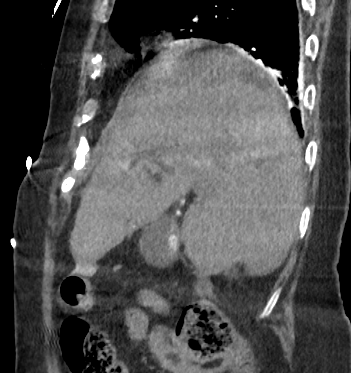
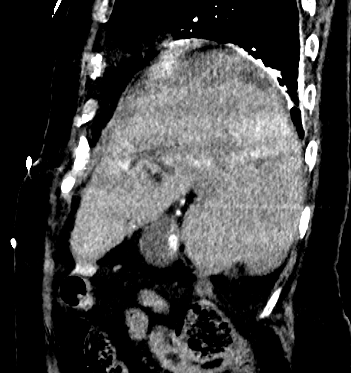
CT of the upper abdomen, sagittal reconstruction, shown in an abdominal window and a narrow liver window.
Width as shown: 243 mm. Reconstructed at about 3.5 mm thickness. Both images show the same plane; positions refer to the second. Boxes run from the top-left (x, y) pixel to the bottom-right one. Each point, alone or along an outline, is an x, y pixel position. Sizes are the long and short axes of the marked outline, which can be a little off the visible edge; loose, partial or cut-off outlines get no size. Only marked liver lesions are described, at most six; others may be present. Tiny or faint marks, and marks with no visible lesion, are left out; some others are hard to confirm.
{"findings": "Hypoattenuating lesion in the right hepatic lobe, posteriorly, about 2.1 x 1.3 cm.", "appearance": "It measures about 20 HU against about 55 HU in the liver around it.", "position": "(241, 67) to (269, 89).", "impression": "Hypoattenuating lesion in the right hepatic lobe, up to 2.1 cm here."}